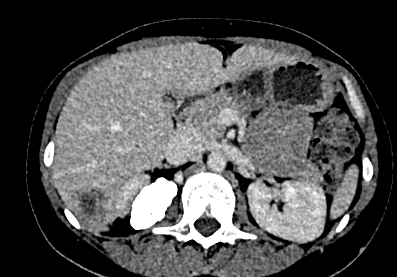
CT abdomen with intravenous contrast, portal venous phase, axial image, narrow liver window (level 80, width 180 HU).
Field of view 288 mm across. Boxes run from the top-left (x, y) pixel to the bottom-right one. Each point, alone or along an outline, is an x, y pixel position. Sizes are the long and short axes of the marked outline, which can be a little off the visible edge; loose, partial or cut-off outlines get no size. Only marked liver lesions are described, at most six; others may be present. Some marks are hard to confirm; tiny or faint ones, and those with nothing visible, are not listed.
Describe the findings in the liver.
A hypoattenuating mass lesion is seen in the right liver lobe, posteriorly.
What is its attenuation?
It measures about 60 HU against about 95 HU in the liver around it. It is partially enhancing, ranging from about 30 to 85 HU.
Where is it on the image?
Position: (92, 203).